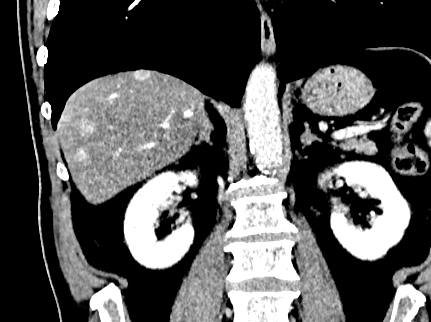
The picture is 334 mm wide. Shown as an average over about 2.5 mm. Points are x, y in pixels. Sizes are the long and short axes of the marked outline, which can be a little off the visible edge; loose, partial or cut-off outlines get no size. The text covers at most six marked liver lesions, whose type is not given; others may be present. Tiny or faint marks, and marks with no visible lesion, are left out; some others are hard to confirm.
CT abdomen, coronal reformat, narrow liver window (level 40, width 180 HU).
Three focal liver lesions are marked on this plane. (1) 1.0 x 1.0 cm hyperattenuating focal lesion in the right lobe, at (87, 127). (2) 0.8 cm hyperattenuating lesion in the right lobe, at (80, 155). (3) Hyperattenuating focal lesion in the right lobe, at (141, 73). Lesion 1's attenuation is about 95 HU; the adjacent liver is about 55 HU.